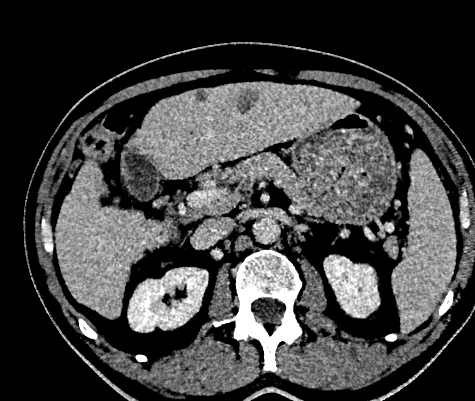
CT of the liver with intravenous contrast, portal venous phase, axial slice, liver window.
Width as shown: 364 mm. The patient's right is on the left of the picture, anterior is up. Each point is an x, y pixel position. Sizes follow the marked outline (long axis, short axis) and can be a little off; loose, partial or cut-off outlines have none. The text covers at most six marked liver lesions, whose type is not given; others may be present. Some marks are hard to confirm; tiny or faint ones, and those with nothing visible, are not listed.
Two focal liver lesions are marked on this slice. (1) Hypoattenuating, poorly enhancing lesion, 19 by 15 mm, in the left hepatic lobe, at (246, 100). (2) 9 mm hypoattenuating lesion in the liver, at (200, 96). Lesion 1 is hypoattenuating to the liver parenchyma by about 40 HU (50 versus 90 HU).